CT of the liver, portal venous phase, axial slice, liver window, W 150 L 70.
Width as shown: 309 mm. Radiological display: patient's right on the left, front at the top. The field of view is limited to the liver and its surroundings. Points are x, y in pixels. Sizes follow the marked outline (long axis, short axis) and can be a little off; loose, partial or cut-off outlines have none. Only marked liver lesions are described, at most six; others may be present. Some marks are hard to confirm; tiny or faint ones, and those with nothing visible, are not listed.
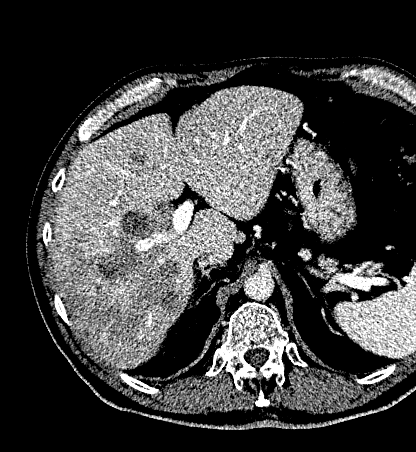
On this image: There are at least three marked areas on this slice; they are parts of at least two liver lesions. (1a) Large hypoattenuating, poorly enhancing part mainly in the right lobe, at (136, 225). (1b) Lobulated hypoattenuating part in the right lobe, at (171, 300). (2) 11 x 9 mm hypoattenuating, poorly enhancing focal lesion in the liver, at (138, 157). Part 1a measures about 60 HU against about 90 HU in the liver around it. It could be a cluster of lesions or two adjacent lesions that have merged.
Summary: Multiple liver lesions. All are hypoattenuating to the liver.